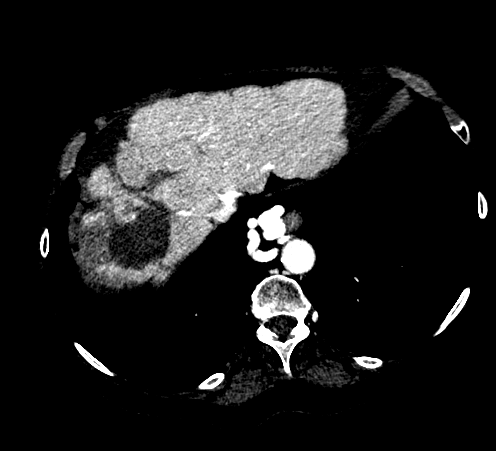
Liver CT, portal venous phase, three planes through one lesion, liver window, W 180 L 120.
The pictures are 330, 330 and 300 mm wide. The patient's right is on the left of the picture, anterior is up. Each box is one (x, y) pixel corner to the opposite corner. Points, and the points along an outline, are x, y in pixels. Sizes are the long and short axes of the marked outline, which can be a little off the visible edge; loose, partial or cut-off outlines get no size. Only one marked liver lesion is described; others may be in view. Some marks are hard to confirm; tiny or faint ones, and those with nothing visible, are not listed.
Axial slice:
A large hypoattenuating lesion is seen in the right lobe. Its attenuation is about 55 HU; the adjacent liver is about 140 HU. It is partially enhancing, ranging from about 35 to 100 HU. Location on the image: (133, 244).
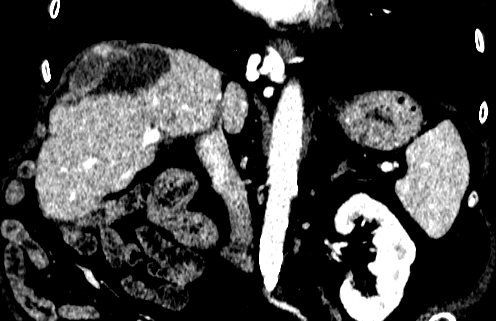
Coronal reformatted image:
71 x 39 mm. Its outline runs through 113,41 132,42 133,44 156,47 165,51 169,62 168,70 154,85 143,89 138,94 107,92 106,94 90,95 83,92 81,100 73,103 75,90 71,80 75,63 79,57 89,51.
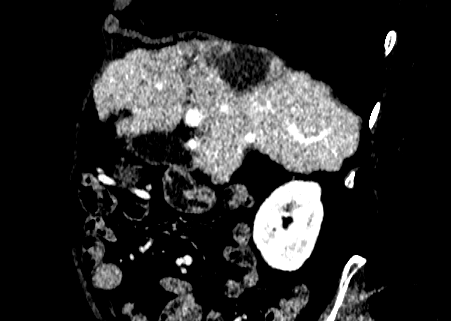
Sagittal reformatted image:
41 x 34 mm. Its outline runs through 224,44 247,45 248,47 256,48 257,50 262,51 267,56 268,70 264,80 246,94 234,94 220,76 218,69 208,61 211,48 215,45.
Impression: Large hypoattenuating lesion in the right lobe.